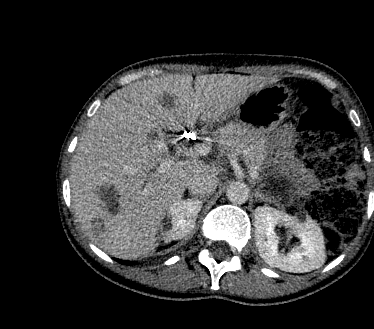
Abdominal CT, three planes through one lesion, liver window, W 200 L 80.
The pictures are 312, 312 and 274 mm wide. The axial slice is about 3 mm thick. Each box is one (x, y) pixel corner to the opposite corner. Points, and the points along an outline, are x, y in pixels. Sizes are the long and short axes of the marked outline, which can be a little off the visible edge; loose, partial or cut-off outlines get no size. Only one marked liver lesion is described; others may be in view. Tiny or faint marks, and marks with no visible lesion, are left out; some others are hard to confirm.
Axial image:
Oval hypoattenuating lesion in the right lobe, about 26 x 18 mm. It is hypoattenuating to the liver parenchyma by about 50 HU (40 versus 90 HU). Location on the image: (96, 185) to (120, 214).
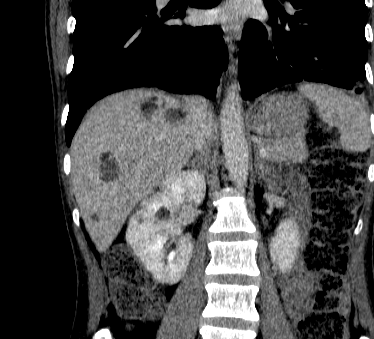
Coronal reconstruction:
25 x 18 mm. Its bounding box is (98, 152) to (120, 181).
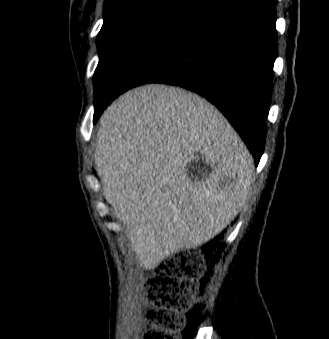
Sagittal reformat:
25 x 23 mm. Its bounding box is (185, 153) to (212, 181).
Conclusion: The lesion spans 21 mm transverse, 25 mm anteroposterior and 25 mm craniocaudal, volume about 5.1 mL.